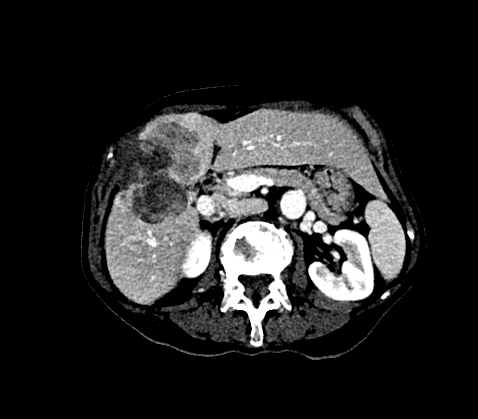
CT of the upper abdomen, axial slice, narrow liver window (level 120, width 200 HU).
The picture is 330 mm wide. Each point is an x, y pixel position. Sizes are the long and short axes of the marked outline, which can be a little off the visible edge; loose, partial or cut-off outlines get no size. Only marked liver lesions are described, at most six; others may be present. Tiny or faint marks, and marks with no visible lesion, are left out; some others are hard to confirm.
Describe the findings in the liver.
Oval hypoattenuating mass mainly in the right lobe, about 7.3 x 5.2 cm.
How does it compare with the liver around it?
Its attenuation is about 85 HU; the adjacent liver is about 145 HU. It is heterogeneous, ranging from about 45 to 130 HU. Its margin is well defined.